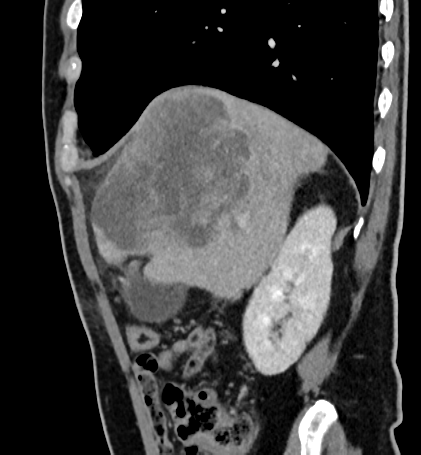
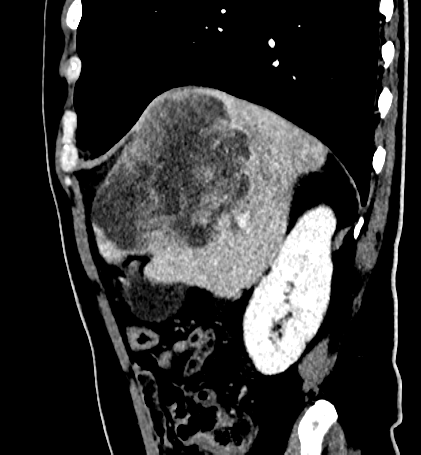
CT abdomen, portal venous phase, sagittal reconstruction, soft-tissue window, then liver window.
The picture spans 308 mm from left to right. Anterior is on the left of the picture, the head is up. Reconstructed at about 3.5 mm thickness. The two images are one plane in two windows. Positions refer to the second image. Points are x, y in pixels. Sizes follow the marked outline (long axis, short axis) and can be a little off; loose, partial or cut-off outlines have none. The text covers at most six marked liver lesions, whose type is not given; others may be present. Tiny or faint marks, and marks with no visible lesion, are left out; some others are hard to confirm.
On this image: A large hypoattenuating mass lesion is seen mostly in the right hepatic lobe, subcapsular. It measures about 40 HU against about 90 HU in the liver around it. It is partially enhancing, ranging from about 20 to 75 HU. It lies at (187, 167).
Summary: Large hypoattenuating mass lesion mostly in the right hepatic lobe on this plane.